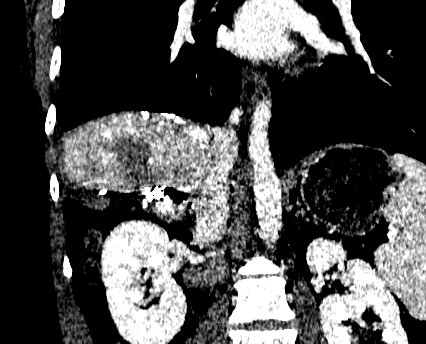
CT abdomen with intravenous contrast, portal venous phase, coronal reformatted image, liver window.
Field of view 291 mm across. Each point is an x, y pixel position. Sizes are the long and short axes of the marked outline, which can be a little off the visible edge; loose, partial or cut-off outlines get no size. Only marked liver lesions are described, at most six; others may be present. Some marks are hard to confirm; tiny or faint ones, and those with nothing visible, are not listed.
Description: This plane shows two marked liver lesions. (1) Oval hypoattenuating lesion, 3.9 x 2.5 cm, in the right lobe, at (132, 156). (2) Hypoattenuating focal lesion, in the right lobe, at (177, 127). This plane passes near its edge. Lesion 1 is hypoattenuating to the liver parenchyma by about 45 HU (75 versus 120 HU).
Conclusion: Multiple liver lesions in the right lobe, up to 3.9 cm here.